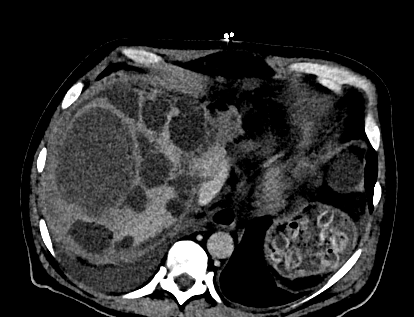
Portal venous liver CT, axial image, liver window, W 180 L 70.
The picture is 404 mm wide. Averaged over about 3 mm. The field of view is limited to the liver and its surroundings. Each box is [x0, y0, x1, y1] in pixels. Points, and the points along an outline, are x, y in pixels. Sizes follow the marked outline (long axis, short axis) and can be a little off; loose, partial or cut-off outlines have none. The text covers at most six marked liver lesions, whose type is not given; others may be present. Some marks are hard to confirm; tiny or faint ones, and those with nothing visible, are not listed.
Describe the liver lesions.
This slice shows four marked areas that join into one lesion outside it. (1a) Hypoattenuating part in the liver, 144 by 95 mm overall, within [57, 108, 200, 217]. (1b) Hypoattenuating part mostly in the left hepatic lobe, 71 by 38 mm overall, outline 115,82 133,85 133,88 137,94 137,102 139,105 146,99 152,99 159,94 163,93 169,97 171,108 167,115 167,121 159,131 155,131 147,127 139,116 132,117 124,113 113,105 101,93 105,87. (1c) Hypoattenuating part in the left hepatic lobe, at (189, 130). (1d) Lobulated hypoattenuating part, 64 by 31 mm overall, in the right liver lobe, outline 76,220 93,222 104,226 112,233 112,240 113,241 117,241 125,236 130,236 133,239 132,245 130,248 119,252 116,252 112,247 109,247 100,254 89,253 77,244 68,232 71,225.
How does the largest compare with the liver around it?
Part 1a measures about 25 HU against about 60 HU in the liver around it. It may consist of adjoining lesions.